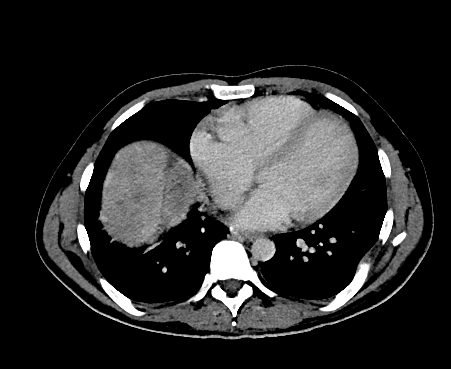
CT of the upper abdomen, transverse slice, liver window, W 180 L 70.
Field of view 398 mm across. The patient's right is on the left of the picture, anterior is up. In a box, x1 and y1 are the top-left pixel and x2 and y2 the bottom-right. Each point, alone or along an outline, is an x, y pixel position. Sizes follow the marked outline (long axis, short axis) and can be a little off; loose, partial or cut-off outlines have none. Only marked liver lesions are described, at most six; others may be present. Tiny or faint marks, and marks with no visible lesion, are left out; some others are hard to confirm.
Findings: This slice shows two marked areas that join into one lesion outside it. (1a) Hypoattenuating part, 9.4 x 5.7 cm, mainly in the right lobe, within x1=101 y1=141 x2=169 y2=243. (1b) Nearly isoattenuating part, in the liver, at (182, 189). Part 1a is hypoattenuating to the liver parenchyma by about 25 HU (70 versus 95 HU).